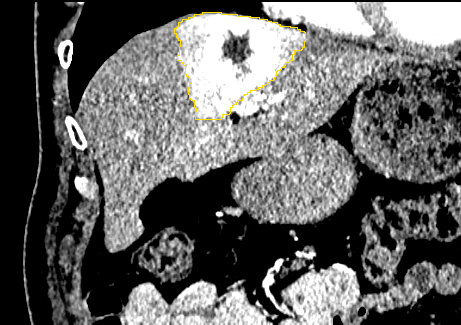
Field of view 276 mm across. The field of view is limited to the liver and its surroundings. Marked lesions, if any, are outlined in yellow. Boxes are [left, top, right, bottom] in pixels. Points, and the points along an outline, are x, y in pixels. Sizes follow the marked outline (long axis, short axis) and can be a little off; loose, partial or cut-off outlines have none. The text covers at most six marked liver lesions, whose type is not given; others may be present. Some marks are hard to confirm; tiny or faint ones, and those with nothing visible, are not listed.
Abdominal CT, coronal reconstruction, liver window, W 180 L 70.
This plane shows a heterogeneous mass in the liver, subcapsular, about 82 by 58 mm.